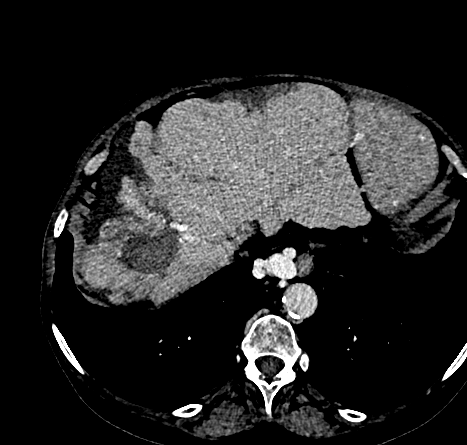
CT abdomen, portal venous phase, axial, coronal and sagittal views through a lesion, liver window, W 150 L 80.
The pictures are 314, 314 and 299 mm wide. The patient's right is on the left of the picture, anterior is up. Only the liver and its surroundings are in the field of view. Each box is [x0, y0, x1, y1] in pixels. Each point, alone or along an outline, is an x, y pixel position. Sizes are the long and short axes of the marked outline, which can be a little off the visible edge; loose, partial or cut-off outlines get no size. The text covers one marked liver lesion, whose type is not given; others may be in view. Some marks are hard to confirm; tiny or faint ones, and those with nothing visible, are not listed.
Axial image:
A poorly enhancing, hypoattenuating mass lesion is seen in the right hepatic lobe. It measures about 50 HU against about 80 HU in the liver around it. It lies at (146, 252).
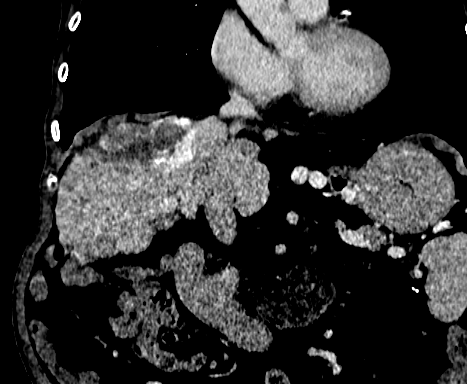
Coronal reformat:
Position: (143, 143).
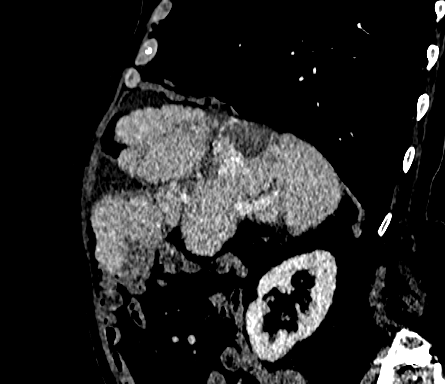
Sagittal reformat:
34 by 24 mm. Its outline runs through 233,122 241,122 242,124 257,124 267,128 271,132 272,142 266,151 262,154 256,155 255,157 244,157 233,144 228,142 223,136 223,129 226,125 232,124.
Summary: Poorly enhancing, hypoattenuating mass lesion in the right hepatic lobe.